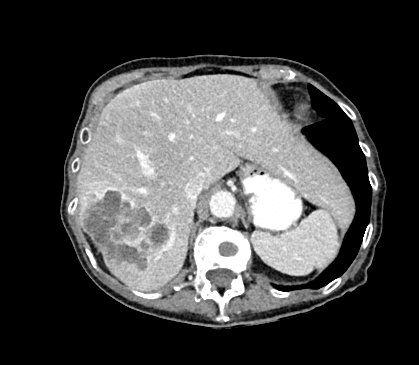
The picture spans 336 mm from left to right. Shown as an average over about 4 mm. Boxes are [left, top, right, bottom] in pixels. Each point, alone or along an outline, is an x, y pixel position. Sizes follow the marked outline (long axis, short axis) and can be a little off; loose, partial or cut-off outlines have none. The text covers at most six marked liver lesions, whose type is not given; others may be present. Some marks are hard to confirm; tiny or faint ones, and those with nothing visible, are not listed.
CT of the liver, axial image, soft-tissue window.
There is a hypoattenuating lesion in the right hepatic lobe, subcapsular, measuring about 72 x 56 mm. It measures about 70 HU against about 135 HU in the liver around it. Its attenuation is heterogeneous, from about 35 to 140 HU. Location on the image: [83, 191, 168, 273].